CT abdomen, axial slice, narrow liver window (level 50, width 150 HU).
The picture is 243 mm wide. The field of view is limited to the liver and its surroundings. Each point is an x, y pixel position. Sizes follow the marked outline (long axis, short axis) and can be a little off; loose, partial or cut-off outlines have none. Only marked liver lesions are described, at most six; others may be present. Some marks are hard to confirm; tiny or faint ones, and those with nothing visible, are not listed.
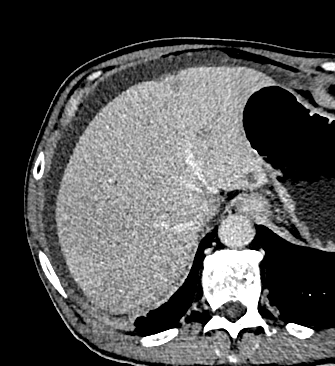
{"findings": "There is a hypoattenuating lesion in the liver, measuring about 1.0 x 0.8 cm.", "appearance": "Its attenuation is about 40 HU; the adjacent liver is about 75 HU.", "position": "(250, 177).", "impression": "Hypoattenuating lesion, 1.0 cm, in the liver."}